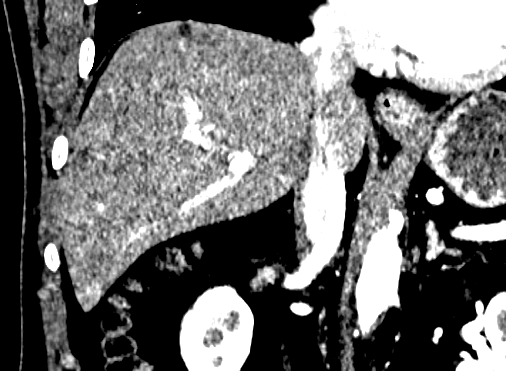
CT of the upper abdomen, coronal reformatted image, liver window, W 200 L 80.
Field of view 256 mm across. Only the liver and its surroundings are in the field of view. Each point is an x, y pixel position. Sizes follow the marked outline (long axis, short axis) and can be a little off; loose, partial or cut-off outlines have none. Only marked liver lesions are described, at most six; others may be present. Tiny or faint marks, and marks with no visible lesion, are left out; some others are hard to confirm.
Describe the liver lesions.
There is a hypoattenuating lesion in the right hepatic lobe, subcapsular, measuring about 0.8 x 0.6 cm. It is too small to characterize.
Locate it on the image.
Location on the image: (184, 31).